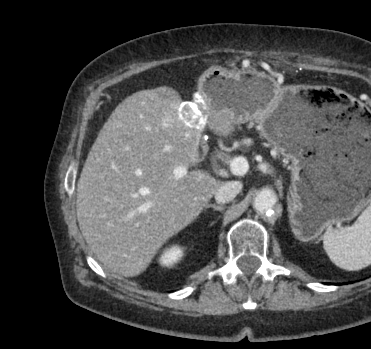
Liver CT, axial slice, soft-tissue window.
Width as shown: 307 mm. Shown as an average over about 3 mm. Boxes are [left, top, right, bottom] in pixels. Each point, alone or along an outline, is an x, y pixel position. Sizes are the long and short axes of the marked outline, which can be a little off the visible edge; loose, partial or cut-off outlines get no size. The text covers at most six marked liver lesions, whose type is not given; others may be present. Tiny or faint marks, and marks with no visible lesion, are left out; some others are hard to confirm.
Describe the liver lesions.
A hyperattenuating lesion is seen in the liver.
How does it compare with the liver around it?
Its attenuation is about 155 HU; the adjacent liver is about 95 HU. It contains markedly hyperattenuating material (over 500 HU) at (194, 107).
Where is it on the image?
Location on the image: (195, 118).